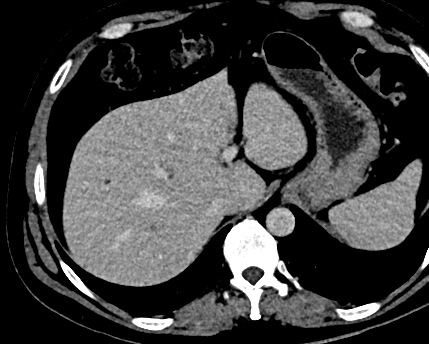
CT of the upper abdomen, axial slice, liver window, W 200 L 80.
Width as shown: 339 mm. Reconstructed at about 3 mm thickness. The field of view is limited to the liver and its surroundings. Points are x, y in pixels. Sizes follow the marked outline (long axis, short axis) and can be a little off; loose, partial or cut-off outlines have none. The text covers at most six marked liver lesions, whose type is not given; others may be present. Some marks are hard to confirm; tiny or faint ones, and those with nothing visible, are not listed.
At least two marked liver lesions are seen on this slice. (1) Hypoattenuating lesion, 6 mm, in the right hepatic lobe, at (107, 181). (2) 4 mm hypoattenuating lesion in the right hepatic lobe, at (152, 227). At this size, both are too small to characterize.